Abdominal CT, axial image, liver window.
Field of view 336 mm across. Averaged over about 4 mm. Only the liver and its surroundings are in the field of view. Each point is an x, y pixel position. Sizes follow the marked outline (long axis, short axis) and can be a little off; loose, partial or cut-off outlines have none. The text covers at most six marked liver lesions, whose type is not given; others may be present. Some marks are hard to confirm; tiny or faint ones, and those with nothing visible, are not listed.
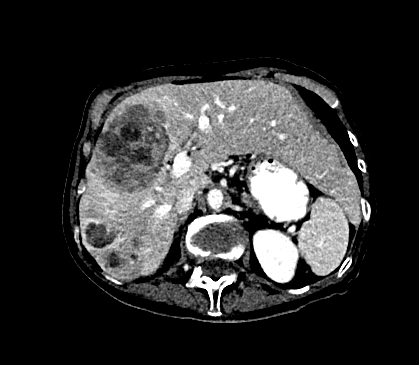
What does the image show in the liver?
There are four marked areas on this slice; they are parts of two liver lesions. (1) Oval hypoattenuating lesion, 7.4 x 5.6 cm, mainly in the right lobe, at (131, 149). (2a) Hypoattenuating part, in the right hepatic lobe, posteriorly, at (116, 258). It is larger on the slices above. (2b) Hypoattenuating part in the right liver lobe, toward the back, at (97, 235). It is larger on the slices above. (2c) Hypoattenuating part in the right liver lobe, posteriorly, at (136, 243). It is larger on the slices above.
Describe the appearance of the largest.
Lesion 1 is hypoattenuating to the liver parenchyma by about 60 HU (80 versus 140 HU). Its attenuation is heterogeneous, from about 40 to 115 HU. Its margin is well defined.